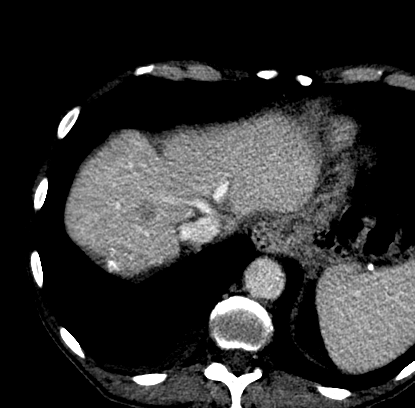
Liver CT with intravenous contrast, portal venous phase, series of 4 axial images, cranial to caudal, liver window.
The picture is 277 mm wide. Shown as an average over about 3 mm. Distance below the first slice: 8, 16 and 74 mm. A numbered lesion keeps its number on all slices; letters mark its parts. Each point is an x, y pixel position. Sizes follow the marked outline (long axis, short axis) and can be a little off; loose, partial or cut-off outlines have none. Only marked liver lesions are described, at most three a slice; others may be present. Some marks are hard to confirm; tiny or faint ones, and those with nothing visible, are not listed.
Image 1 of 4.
(1) This slice shows a hypoattenuating lesion in the liver. Position: (147, 210).
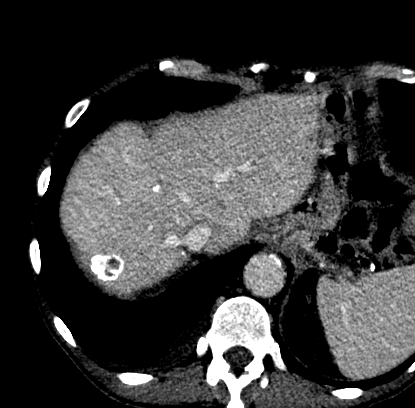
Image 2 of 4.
(2) Hyperattenuating lesion in the right lobe, posteriorly, about 21 x 17 mm. It measures about 205 HU against about 120 HU in the liver around it. It contains markedly hyperattenuating material (over 300 HU).
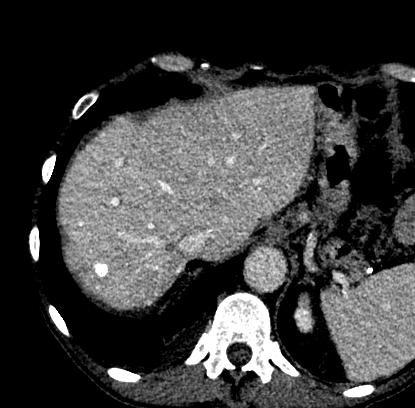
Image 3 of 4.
(2) There is a rounded markedly hyperattenuating lesion in the right liver lobe, toward the back. It is larger on the slices above. A markedly hyperattenuating focus of over 300 HU lies within it. Position: (101, 268).
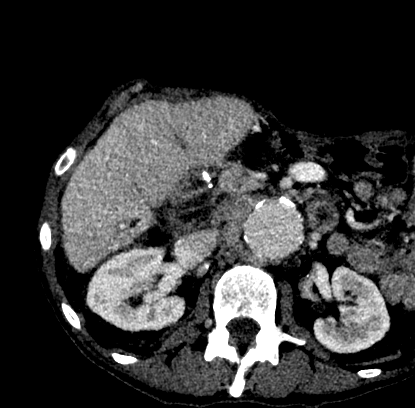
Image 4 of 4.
No liver lesion is outlined on this slice. The liver measures about 120 HU.
Impression: Two liver lesions are marked in the scan. The largest is 2.1 x 1.7 x 1.8 cm in extent (transverse x anteroposterior x craniocaudal), about 3.1 mL.